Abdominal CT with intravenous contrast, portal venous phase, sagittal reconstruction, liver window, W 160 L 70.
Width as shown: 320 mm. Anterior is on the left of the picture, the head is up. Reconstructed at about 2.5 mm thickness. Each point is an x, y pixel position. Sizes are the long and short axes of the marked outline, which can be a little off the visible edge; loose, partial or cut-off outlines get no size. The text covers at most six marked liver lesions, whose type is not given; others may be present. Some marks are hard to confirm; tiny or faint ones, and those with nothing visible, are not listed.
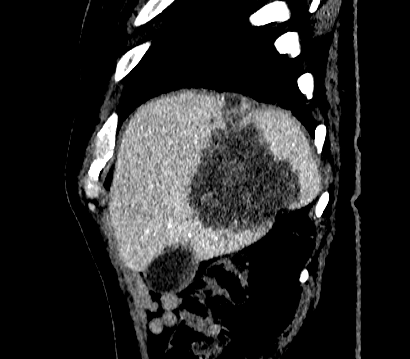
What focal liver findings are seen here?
There is a hypoattenuating mass in the right liver lobe, measuring about 10.9 x 8.7 cm.
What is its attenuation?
It measures about 30 HU against about 95 HU in the liver around it.